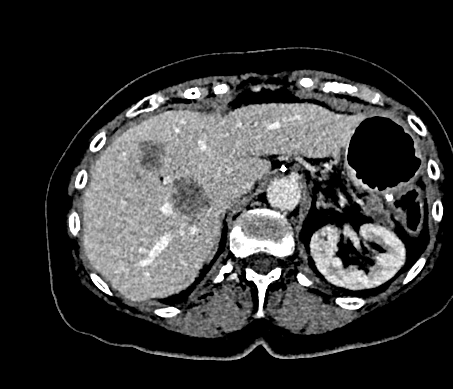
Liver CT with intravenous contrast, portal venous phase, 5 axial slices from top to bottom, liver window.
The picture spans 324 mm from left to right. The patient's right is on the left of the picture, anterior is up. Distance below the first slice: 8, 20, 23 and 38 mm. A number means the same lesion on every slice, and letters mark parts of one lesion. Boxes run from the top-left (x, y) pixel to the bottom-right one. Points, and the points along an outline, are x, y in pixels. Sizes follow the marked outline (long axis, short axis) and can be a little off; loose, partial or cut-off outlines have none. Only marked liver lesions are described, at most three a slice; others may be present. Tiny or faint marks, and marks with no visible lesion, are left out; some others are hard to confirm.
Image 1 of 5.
This slice shows two marked liver lesions. (1) 32 x 26 mm poorly enhancing, hypoattenuating mass lesion mostly in the right hepatic lobe, within (171, 178) to (210, 215). (2) Rounded hypoattenuating lesion in the right liver lobe, at (151, 154). This slice passes near its upper end. Lesion 1 is hypoattenuating to the liver parenchyma by about 45 HU (60 versus 105 HU).
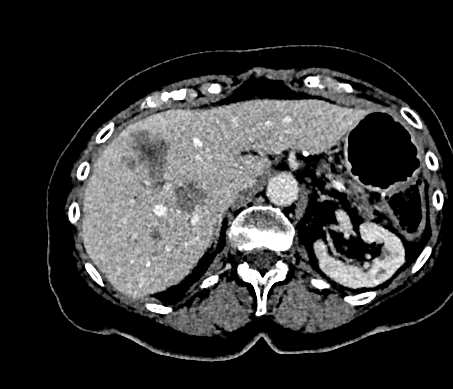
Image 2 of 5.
This slice shows three marked liver lesions. (2) Hypoattenuating mass, in the right hepatic lobe, at (147, 153). (1) Round hypoattenuating lesion, 24 x 22 mm, in the right hepatic lobe, within (175, 181) to (205, 212). (3) Hypoattenuating lesion, 8 mm, in the right liver lobe, within (151, 230) to (160, 239). At this size, lesion 3 is too small to characterize. Lesion 2 is hypoattenuating to the liver parenchyma by about 45 HU (65 versus 110 HU). It enhances only in part, measuring from about 35 to 100 HU.
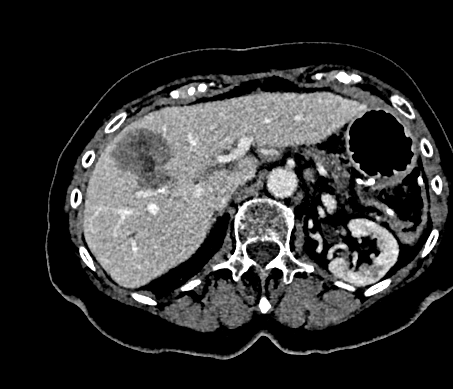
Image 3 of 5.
(2) There is a poorly enhancing, hypoattenuating lesion in the right liver lobe, measuring about 48 x 38 mm. It is hypoattenuating to the liver parenchyma by about 45 HU (60 versus 105 HU). Location on the image: (111, 128) to (171, 188).
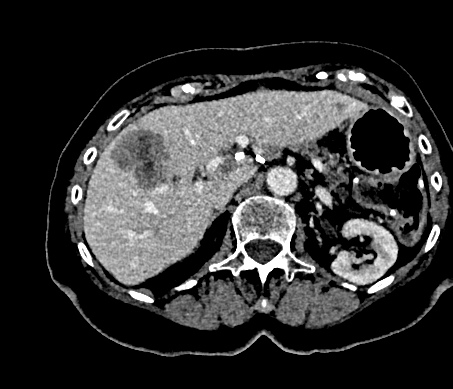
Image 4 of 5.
Two focal liver lesions are marked on this slice. (2) 46 x 37 mm hypoattenuating mass in the right lobe, within (111, 129) to (170, 189). (4) Hypoattenuating lesion, 4 mm, in the left hepatic lobe, within (337, 104) to (341, 107). At this size, lesion 4 is too small to characterize. Lesion 2's attenuation is about 65 HU; the adjacent liver is about 105 HU.
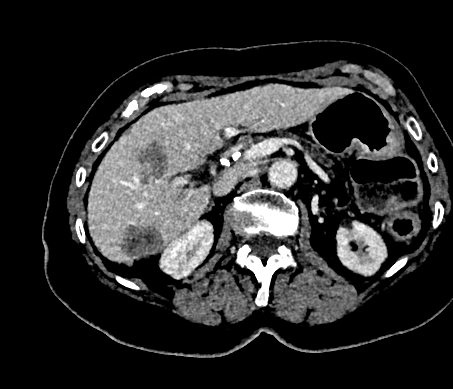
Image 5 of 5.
Two marked liver lesions are seen on this slice. (5) Oval poorly enhancing, hypoattenuating mass, 31 x 22 mm, in the right lobe, within (121, 226) to (162, 255). (2) 31 x 23 mm hypoattenuating mass lesion in the right lobe, within (137, 142) to (167, 183). Lesion 5's attenuation is about 55 HU; the adjacent liver is about 105 HU.
IMPRESSION: The scan holds five marked liver lesions in both lobes.